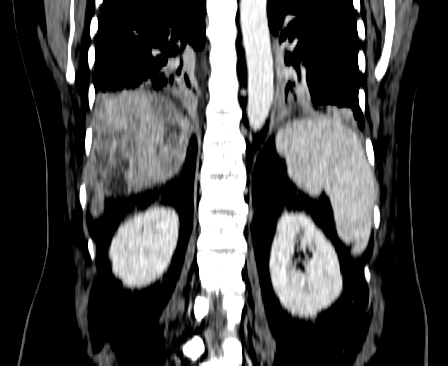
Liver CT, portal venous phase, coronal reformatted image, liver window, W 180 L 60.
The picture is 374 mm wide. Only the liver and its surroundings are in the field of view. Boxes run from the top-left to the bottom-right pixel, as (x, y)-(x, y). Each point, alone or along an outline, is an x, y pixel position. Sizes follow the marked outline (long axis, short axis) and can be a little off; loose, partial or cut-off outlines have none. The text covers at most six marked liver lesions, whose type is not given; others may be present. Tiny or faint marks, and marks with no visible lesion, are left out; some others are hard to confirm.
Findings: Two marked liver lesions are seen on this plane. (1) Large hypoattenuating lesion, in the right lobe, abutting the liver capsule, at (107, 173). (2) Hypoattenuating mass lesion mainly in the right lobe, at (174, 139). Lesion 1 measures about 45 HU against about 75 HU in the liver around it. It is partially enhancing, ranging from about 0 to 70 HU. It could be a cluster of lesions or two adjacent lesions that have merged.
Summary: Multiple liver lesions in the right lobe.